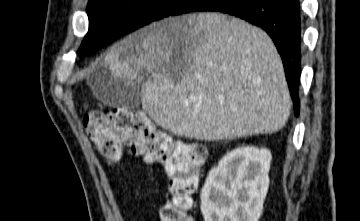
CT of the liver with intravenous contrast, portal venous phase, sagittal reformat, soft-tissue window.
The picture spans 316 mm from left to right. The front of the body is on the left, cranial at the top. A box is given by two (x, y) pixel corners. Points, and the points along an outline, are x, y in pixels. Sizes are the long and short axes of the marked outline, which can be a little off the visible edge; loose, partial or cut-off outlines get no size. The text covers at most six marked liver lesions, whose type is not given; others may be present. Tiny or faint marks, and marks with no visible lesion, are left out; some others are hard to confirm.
- Findings: This plane shows a hypoattenuating, poorly enhancing lesion in the right lobe, about 82 x 57 mm.
- Appearance: It measures about 50 HU against about 90 HU in the liver around it.
- Position: (115, 15)-(207, 82).
- Impression: Hypoattenuating, poorly enhancing lesion in the right lobe, up to 8.2 cm here.